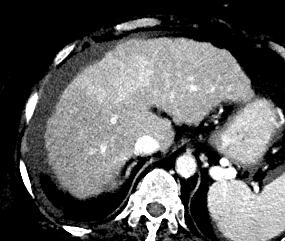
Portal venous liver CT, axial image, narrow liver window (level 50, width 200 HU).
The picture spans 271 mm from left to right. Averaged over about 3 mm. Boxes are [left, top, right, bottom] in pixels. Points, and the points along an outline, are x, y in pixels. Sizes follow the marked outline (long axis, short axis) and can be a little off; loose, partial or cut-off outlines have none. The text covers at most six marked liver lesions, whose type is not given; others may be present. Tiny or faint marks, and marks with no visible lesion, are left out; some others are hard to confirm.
FINDINGS: Slightly hyperattenuating lesion in the liver, about 70 by 50 mm. It measures about 100 HU against about 85 HU in the liver around it. Its outline runs through 108,52 116,52 120,55 122,59 132,56 141,56 146,60 148,64 148,81 145,86 140,91 125,97 118,104 109,104 96,99 89,91 80,87 77,83 78,73 82,70 85,70 88,66 99,61.
Summary: Slightly hyperattenuating lesion, 7.0 cm, in the liver.